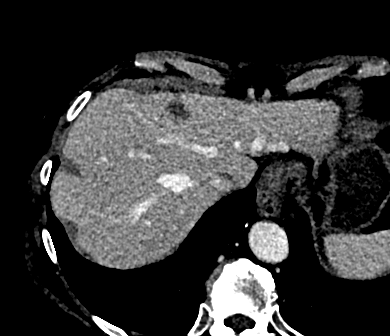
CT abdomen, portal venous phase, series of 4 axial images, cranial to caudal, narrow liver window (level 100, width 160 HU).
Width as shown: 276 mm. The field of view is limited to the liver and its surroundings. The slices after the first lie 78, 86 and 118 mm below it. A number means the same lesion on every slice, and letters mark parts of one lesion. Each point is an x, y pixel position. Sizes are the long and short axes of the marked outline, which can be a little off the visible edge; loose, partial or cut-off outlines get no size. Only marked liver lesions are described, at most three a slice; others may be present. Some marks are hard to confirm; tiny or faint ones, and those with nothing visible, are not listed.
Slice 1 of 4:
(1) This slice shows a round poorly enhancing, hypoattenuating focal lesion in the liver, about 1.8 x 1.5 cm. Its attenuation is about 60 HU; the adjacent liver is about 105 HU.
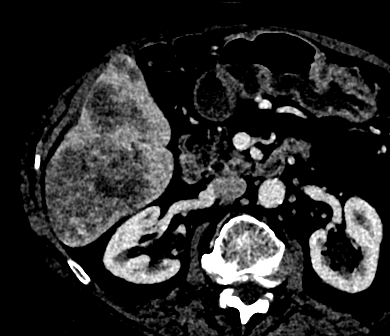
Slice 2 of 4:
One marked liver lesion appears as two separate parts on this slice. (2a) Lobulated hypoattenuating part in the right lobe, 11.3 x 7.3 cm overall, at (86, 184). (2b) Hypoattenuating part, 2.2 x 1.0 cm, in the liver, at (120, 64). Part 2a's attenuation is about 65 HU; the adjacent liver is about 110 HU. It enhances only in part, measuring from about 35 to 90 HU.
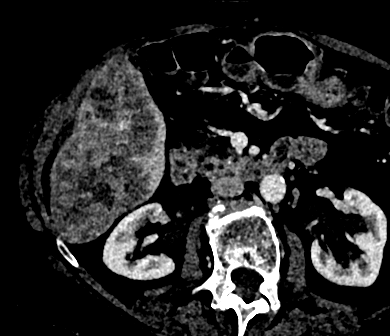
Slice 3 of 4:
(2) A mass is seen mainly in the right lobe, subcapsular; it measures about 13.4 x 7.0 cm on this slice. It is partially enhancing, ranging from about 35 to 95 HU.
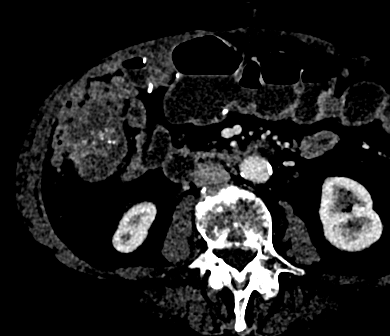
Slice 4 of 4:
(2) Large ovoid mass lesion in the right lobe, subcapsular. This slice passes near its lower end. It enhances only in part, measuring from about 35 to 90 HU. It lies at (95, 137).
IMPRESSION: Two liver lesions are marked in the scan. The largest has a longest axial diameter of 136 mm over all slices, spans 83 mm from top to bottom and holds about 270 mL.